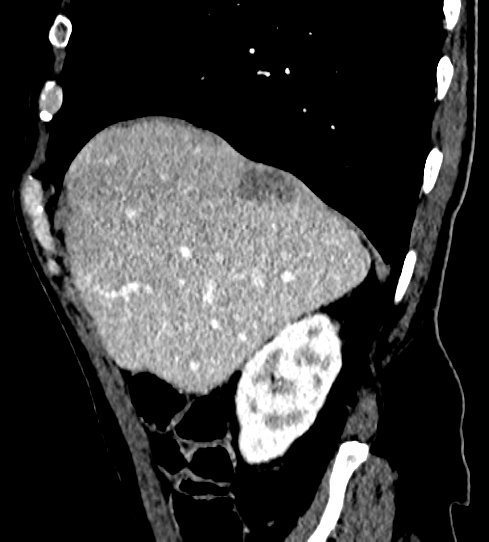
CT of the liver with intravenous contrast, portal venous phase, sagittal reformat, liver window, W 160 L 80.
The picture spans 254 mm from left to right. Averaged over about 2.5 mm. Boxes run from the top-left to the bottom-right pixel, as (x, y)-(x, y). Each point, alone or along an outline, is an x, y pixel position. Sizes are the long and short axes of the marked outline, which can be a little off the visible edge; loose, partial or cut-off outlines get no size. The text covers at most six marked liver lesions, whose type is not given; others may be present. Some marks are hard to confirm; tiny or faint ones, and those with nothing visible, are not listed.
- Findings: Oval hypoattenuating mass lesion in the right hepatic lobe, subcapsular, about 3.1 x 2.1 cm.
- Appearance: It is hypoattenuating to the liver parenchyma by about 30 HU (70 versus 100 HU).
- Position: (238, 166)-(296, 207).
- Impression: Oval hypoattenuating mass lesion in the right hepatic lobe, up to 3.1 cm here.